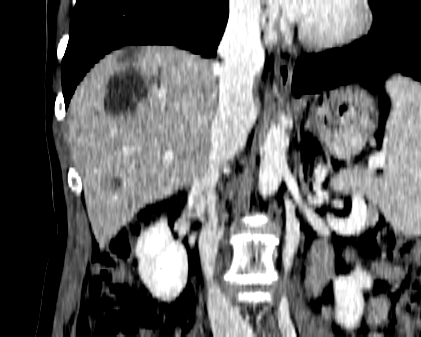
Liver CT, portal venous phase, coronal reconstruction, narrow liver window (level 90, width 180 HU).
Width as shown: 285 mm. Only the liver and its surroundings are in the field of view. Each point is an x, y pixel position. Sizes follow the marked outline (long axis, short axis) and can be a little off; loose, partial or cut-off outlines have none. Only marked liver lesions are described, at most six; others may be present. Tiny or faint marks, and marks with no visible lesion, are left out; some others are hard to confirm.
Description: This plane shows two marked liver lesions. (1) Poorly enhancing, hypoattenuating lesion, 4.8 x 2.8 cm overall, in the right liver lobe, at (123, 92). (2) Hypoattenuating lesion, in the right hepatic lobe, at (113, 184). Lesion 1 is hypoattenuating to the liver parenchyma by about 70 HU (40 versus 110 HU). It may consist of adjoining lesions.
Impression: Two liver lesions in the right lobe, the largest 4.8 cm on this plane.